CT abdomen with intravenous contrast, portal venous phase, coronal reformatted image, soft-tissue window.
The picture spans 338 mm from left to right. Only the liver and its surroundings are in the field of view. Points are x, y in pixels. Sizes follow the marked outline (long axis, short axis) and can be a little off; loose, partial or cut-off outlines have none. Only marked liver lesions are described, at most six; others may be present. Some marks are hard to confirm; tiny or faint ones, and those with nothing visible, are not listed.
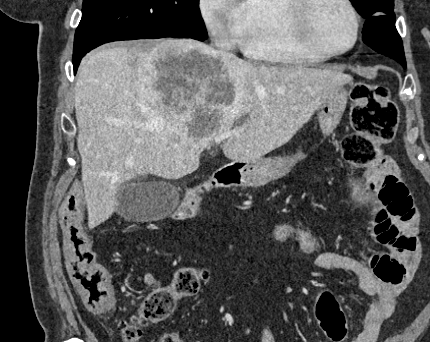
Description: There is a large hypoattenuating mass lesion mostly in the left hepatic lobe, abutting the liver capsule. Its attenuation is about 60 HU; the adjacent liver is about 115 HU. It enhances only in part, measuring from about 20 to 135 HU. Position: (180, 82).
Summary: Large hypoattenuating mass lesion mostly in the left hepatic lobe.